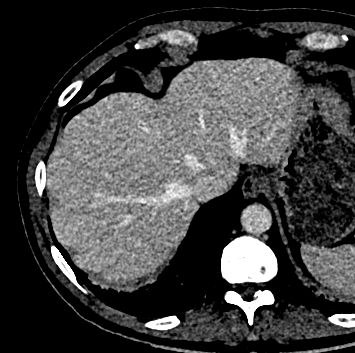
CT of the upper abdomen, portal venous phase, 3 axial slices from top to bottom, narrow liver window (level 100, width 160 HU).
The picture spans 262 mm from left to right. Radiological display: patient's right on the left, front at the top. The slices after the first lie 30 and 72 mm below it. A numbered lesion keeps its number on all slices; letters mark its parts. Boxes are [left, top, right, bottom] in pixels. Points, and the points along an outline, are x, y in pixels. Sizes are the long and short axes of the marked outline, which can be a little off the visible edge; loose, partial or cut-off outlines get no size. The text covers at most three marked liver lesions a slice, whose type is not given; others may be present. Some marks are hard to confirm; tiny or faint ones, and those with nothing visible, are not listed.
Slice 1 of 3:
No liver lesion is outlined on this slice. Liver attenuation is about 105 HU.
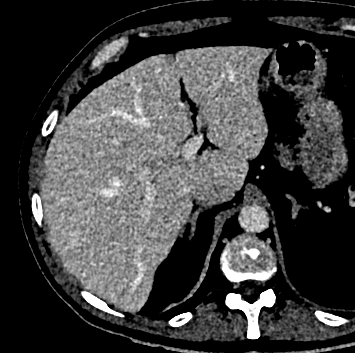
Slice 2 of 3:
No liver lesion is outlined on this slice. The liver measures about 110 HU.
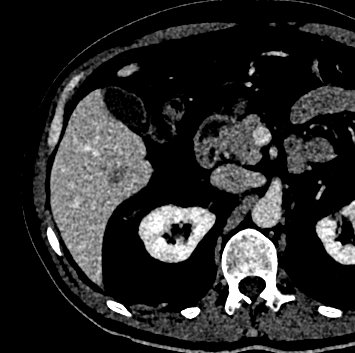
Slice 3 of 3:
(1) A hypoattenuating lesion is seen in the right hepatic lobe; it measures about 16 by 12 mm on this slice. It measures about 75 HU against about 105 HU in the liver around it. It lies within [108, 167, 127, 184].
IMPRESSION: One liver lesion is marked in the scan in the right lobe. It has a longest axial diameter of 16 mm over all slices, spans 13 mm from top to bottom and holds about 1.4 mL.